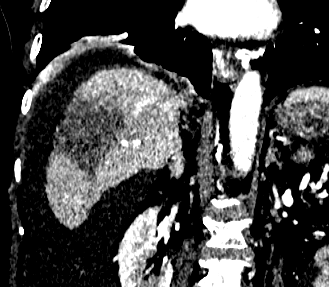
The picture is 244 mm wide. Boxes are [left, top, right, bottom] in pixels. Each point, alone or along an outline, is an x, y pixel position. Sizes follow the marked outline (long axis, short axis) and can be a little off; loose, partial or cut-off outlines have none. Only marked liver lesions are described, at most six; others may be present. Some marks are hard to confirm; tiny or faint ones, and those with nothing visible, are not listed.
CT of the liver, coronal reconstruction, liver window, W 160 L 100.
Findings: A hypoattenuating lesion is seen in the right lobe; it measures about 62 by 53 mm on this plane. It measures about 70 HU against about 120 HU in the liver around it. Its outline runs through 75,97 100,97 104,100 113,101 123,115 124,126 117,133 116,138 106,152 103,161 95,168 93,178 90,178 86,172 80,169 77,164 70,158 66,157 63,154 57,153 54,145 55,135 63,118 65,110.
Conclusion: Hypoattenuating lesion in the right lobe, 6.2 cm on this plane.